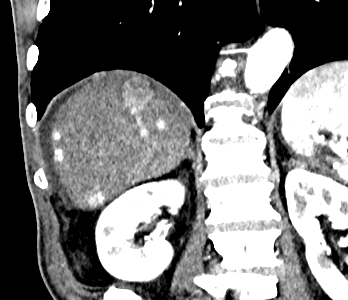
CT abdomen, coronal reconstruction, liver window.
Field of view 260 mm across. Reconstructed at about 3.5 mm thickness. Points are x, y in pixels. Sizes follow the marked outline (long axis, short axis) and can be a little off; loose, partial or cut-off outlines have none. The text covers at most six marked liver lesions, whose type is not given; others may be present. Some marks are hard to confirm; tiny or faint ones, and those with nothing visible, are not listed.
Findings: This plane shows at least five marked liver lesions. (1) Round hyperattenuating focal lesion, 2.5 x 2.1 cm, in the right hepatic lobe, at (137, 92). (2) Oval hyperattenuating lesion, 1.3 x 0.9 cm, in the right liver lobe, at (95, 199). (3) 1.2 x 1.1 cm hyperattenuating lesion in the right hepatic lobe, at (59, 154). (4) 1.0 x 0.9 cm hyperattenuating lesion in the right hepatic lobe, at (162, 123). (5) Hyperattenuating lesion, in the right liver lobe, at (55, 135). Lesion 1 measures about 60 HU against about 40 HU in the liver around it.
IMPRESSION: Multiple liver lesions in the right lobe, up to 2.5 cm here. All are hyperattenuating to the liver.